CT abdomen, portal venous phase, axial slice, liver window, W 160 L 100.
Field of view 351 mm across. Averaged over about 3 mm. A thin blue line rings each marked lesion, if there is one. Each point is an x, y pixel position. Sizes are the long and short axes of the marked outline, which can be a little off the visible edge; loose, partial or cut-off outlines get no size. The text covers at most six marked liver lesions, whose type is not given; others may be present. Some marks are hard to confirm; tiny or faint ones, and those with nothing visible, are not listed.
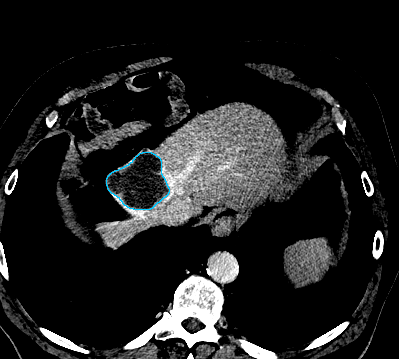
{"findings": "Hypoattenuating, poorly enhancing lesion in the liver, abutting the liver capsule, about 5.5 x 5.0 cm.", "appearance": "Its attenuation is about 35 HU; the adjacent liver is about 120 HU.", "impression": "Hypoattenuating, poorly enhancing lesion in the liver, up to 5.5 cm here."}